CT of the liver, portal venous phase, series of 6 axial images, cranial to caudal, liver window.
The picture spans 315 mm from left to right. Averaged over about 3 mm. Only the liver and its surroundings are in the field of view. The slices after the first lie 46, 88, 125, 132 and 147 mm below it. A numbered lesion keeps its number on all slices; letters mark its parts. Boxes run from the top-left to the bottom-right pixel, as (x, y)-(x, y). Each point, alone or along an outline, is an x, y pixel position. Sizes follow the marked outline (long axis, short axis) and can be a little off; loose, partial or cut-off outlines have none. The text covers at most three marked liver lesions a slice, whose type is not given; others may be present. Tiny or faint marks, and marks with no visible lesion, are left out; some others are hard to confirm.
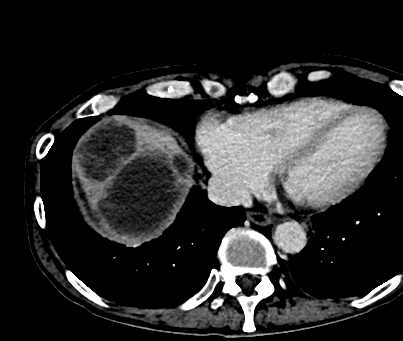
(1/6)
(1) Lobulated hypoattenuating lesion mainly in the right lobe, subcapsular, about 97 by 82 mm overall. It measures about 30 HU against about 75 HU in the liver around it. Its outline is notched, as when neighboring lesions touch. Its bounding box is (76, 120)-(191, 238).
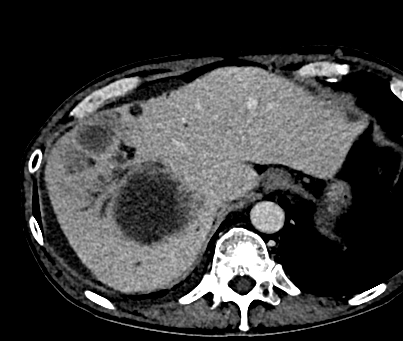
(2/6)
This slice shows three marked areas, which belong to two liver lesions. (1a) 69 by 62 mm hypoattenuating part mostly in the right hepatic lobe, within (115, 164)-(201, 243). (1b) 58 by 26 mm hypoattenuating part in the right hepatic lobe, within (67, 112)-(117, 172). (2) 11 by 11 mm round hypoattenuating lesion in the liver, within (129, 103)-(142, 116). Part 1a is hypoattenuating to the liver parenchyma by about 55 HU (30 versus 85 HU).
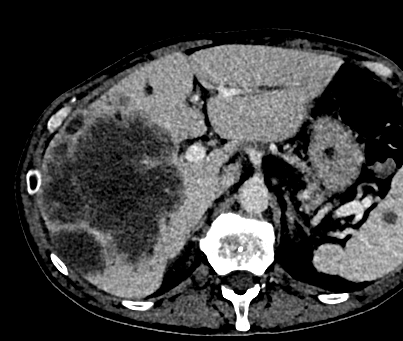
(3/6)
This slice shows at least two marked liver lesions. (1) 135 by 110 mm hypoattenuating, poorly enhancing lesion mostly in the right hepatic lobe, within (36, 112)-(183, 275). (3) 8 mm hypoattenuating lesion in the liver, within (144, 85)-(152, 94). Lesion 1's attenuation is about 35 HU; the adjacent liver is about 90 HU.
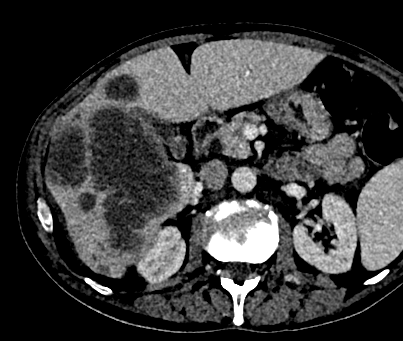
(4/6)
There are four marked areas on this slice; they are parts of three liver lesions. (1a) Poorly enhancing, hypoattenuating part mostly in the right hepatic lobe, 120 by 91 mm overall, within (46, 106)-(179, 255). (4) Hypoattenuating lesion, 27 by 21 mm, mainly in the right lobe, within (105, 75)-(138, 101). (1b) Rounded hypoattenuating part, 16 by 15 mm, in the right hepatic lobe, within (79, 193)-(96, 210). Part 1a measures about 35 HU against about 80 HU in the liver around it. Its outline is notched, as when neighboring lesions touch.
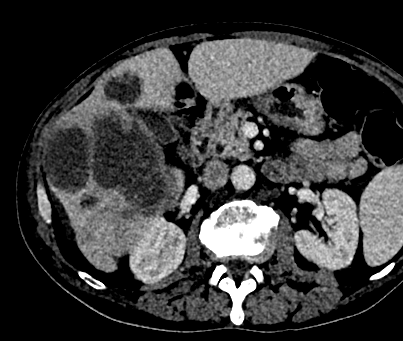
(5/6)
This slice shows three marked areas, which belong to two liver lesions. (1a) Poorly enhancing, hypoattenuating part mostly in the right hepatic lobe, 114 by 70 mm overall, within (40, 112)-(177, 219). (4) Rounded hypoattenuating lesion, 30 by 26 mm, mainly in the right lobe, within (104, 72)-(141, 104). (1b) 14 by 11 mm hypoattenuating part in the right lobe, within (80, 195)-(97, 208). Part 1a measures about 35 HU against about 80 HU in the liver around it. Its outline is notched, as when neighboring lesions touch.
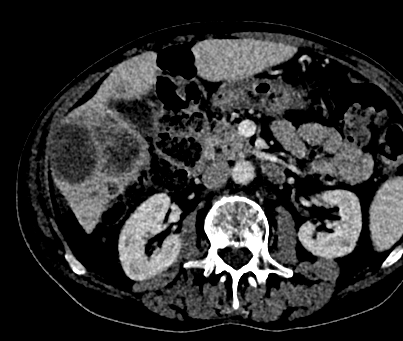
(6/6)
Two marked liver lesions are seen on this slice. (1) Large poorly enhancing, hypoattenuating lesion, in the right hepatic lobe, at (73, 150). It is larger on the slices above. (5) Hypoattenuating focal lesion, 8 mm, in the right hepatic lobe, within (108, 184)-(117, 193). At this size, lesion 5 is too small to characterize. Lesion 1 measures about 40 HU against about 75 HU in the liver around it.
Conclusion: The scan holds six marked liver lesions. The largest has a longest axial diameter of 136 mm over all slices, spans 187 mm from top to bottom and holds about 1,100 mL.